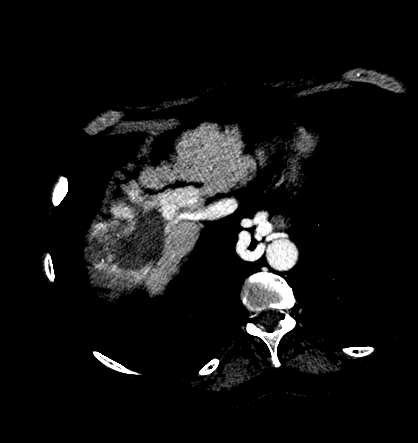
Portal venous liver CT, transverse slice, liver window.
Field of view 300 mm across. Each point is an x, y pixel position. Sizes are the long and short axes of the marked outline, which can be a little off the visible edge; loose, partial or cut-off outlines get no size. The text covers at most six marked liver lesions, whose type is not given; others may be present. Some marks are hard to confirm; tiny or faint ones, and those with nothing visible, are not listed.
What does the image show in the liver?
A large poorly enhancing, hypoattenuating mass lesion is seen in the right liver lobe.
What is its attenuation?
Its attenuation is about 55 HU; the adjacent liver is about 115 HU. It is well defined.
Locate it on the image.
It lies at (141, 244).